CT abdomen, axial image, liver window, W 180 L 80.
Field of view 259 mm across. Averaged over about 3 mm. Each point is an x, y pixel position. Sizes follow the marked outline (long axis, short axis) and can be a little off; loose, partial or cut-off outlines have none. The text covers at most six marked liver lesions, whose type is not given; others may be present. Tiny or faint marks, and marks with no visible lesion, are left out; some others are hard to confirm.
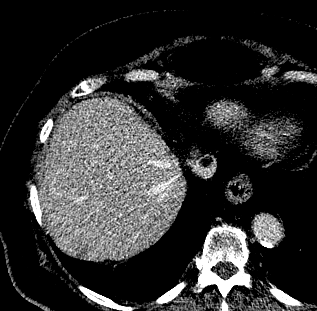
Hypoattenuating focal lesion in the right lobe, posteriorly, abutting the liver capsule. It is larger on the slices below. It is hypoattenuating to the liver parenchyma by about 30 HU (60 versus 90 HU). Position: (83, 250).